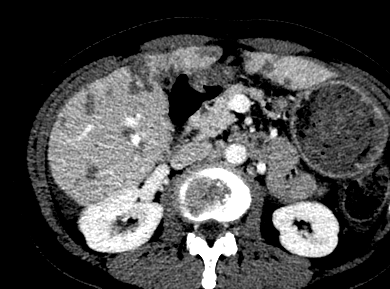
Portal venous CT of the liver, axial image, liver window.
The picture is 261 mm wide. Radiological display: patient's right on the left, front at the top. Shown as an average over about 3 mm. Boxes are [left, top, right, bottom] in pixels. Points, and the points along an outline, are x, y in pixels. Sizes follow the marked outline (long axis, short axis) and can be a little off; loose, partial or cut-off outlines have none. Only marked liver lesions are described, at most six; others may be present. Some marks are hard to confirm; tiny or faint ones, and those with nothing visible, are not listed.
This slice shows six marked areas, which belong to five liver lesions. (1) Hypoattenuating lesion, in the liver, at (137, 71). (2) 14 by 7 mm hypoattenuating lesion in the right liver lobe, toward the front, within [85, 94, 94, 114]. (3) Hypoattenuating focal lesion, 10 by 8 mm, in the right lobe, within [86, 166, 97, 180]. (4a) 8 mm hypoattenuating part in the liver, within [130, 86, 140, 95]. (4b) 7 mm hypoattenuating part in the liver, within [144, 83, 153, 92]. (5) Hypoattenuating lesion, in the left lobe, at (268, 66). It is larger on the slices above. Lesion 4 is too small to characterize. Lesion 1 is hypoattenuating to the liver parenchyma by about 50 HU (65 versus 115 HU).